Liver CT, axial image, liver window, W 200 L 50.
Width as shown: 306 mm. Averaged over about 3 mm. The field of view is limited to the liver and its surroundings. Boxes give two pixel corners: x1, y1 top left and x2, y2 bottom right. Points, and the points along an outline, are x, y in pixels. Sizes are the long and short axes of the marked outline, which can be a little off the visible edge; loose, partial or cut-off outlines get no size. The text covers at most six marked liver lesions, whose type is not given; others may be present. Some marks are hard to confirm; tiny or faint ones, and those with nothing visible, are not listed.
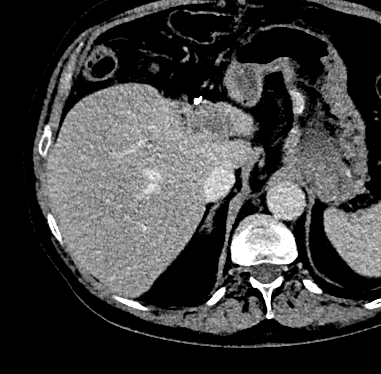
On this image: There is a hypoattenuating lesion in the liver. It measures about 50 HU against about 75 HU in the liver around it. Location on the image: (215, 123).
Conclusion: Hypoattenuating lesion in the liver on this slice.